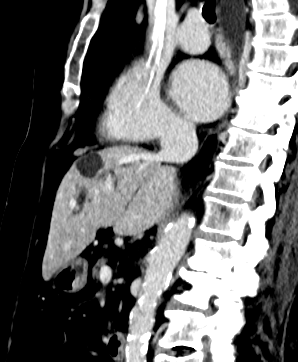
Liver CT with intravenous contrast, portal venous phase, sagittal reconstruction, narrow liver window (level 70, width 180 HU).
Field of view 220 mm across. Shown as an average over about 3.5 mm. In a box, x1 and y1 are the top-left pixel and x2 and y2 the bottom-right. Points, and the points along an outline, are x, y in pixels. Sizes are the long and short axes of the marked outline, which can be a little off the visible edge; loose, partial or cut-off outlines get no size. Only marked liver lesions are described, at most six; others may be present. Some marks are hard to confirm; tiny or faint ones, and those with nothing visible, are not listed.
- Findings: This plane shows a hypoattenuating lesion in the left liver lobe, about 20 x 18 mm.
- Appearance: It is hypoattenuating to the liver parenchyma by about 75 HU (15 versus 90 HU). Its margin is well defined.
- Position: Its outline runs through 87,152 95,152 99,154 102,161 101,168 93,176 82,175 76,167 76,161 78,157 81,154.
- Impression: Hypoattenuating lesion in the left liver lobe, 2.0 cm on this plane.